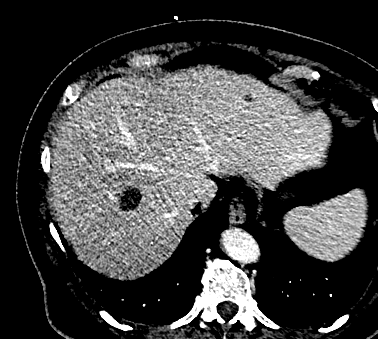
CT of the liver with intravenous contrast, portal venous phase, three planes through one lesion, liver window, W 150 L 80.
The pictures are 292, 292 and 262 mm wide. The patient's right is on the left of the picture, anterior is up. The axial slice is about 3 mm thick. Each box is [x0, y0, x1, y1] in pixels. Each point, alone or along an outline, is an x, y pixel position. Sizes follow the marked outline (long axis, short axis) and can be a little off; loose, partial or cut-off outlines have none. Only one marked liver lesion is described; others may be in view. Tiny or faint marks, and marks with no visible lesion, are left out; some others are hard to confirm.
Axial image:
There is a hypoattenuating lesion in the right liver lobe, measuring about 19 x 15 mm. It is hypoattenuating to the liver parenchyma by about 85 HU (5 versus 90 HU). It is well defined. Position: [120, 188, 141, 209].
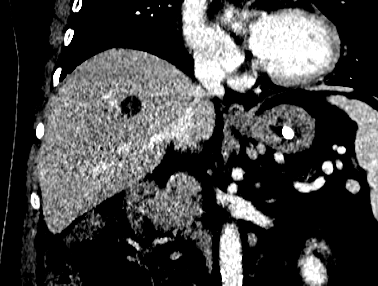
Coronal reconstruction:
17 x 16 mm. It lies within [120, 96, 141, 117].
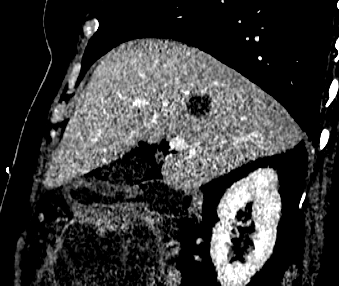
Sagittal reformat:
18 x 16 mm. Its bounding box is [188, 96, 209, 117].
Summary: The lesion is 1.7 x 1.8 x 1.7 cm in extent (transverse x anteroposterior x craniocaudal), about 2.5 mL.